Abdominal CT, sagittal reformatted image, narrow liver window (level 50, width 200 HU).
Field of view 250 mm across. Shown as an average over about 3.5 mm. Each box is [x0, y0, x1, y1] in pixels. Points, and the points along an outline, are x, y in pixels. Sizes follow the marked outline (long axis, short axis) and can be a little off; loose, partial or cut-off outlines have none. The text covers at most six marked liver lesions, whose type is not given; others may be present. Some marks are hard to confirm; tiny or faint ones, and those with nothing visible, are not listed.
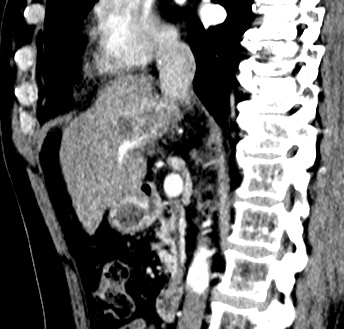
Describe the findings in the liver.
There is a lobulated heterogeneous lesion mostly in the left hepatic lobe.
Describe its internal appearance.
It is heterogeneous, ranging from about 35 to 90 HU. It could be a cluster of lesions or two adjacent lesions that have merged.
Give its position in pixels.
It lies at (145, 127).